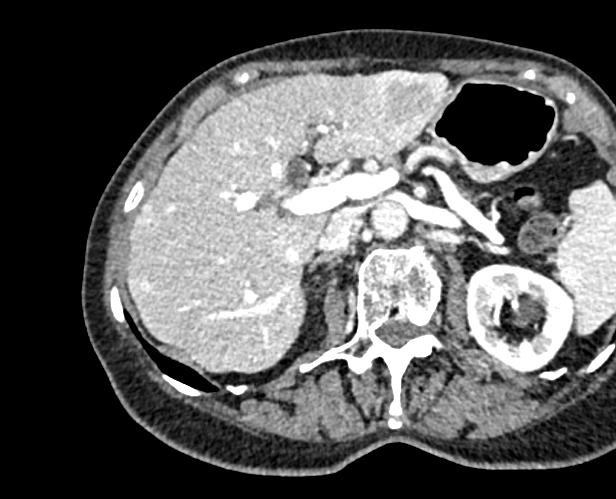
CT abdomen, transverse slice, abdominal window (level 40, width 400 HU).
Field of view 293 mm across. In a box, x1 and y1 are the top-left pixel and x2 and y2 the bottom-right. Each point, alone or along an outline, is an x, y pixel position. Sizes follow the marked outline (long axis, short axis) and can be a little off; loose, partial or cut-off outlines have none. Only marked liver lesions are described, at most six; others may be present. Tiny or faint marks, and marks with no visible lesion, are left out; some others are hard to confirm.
Findings: A hypoattenuating lesion is seen in the left hepatic lobe; it measures about 24 x 22 mm on this slice. Its attenuation is about 140 HU; the adjacent liver is about 170 HU. Its attenuation is heterogeneous, from about 110 to 175 HU. Position: x1=385 y1=76 x2=434 y2=122.
Conclusion: Hypoattenuating lesion in the left hepatic lobe, 2.4 cm on this slice.